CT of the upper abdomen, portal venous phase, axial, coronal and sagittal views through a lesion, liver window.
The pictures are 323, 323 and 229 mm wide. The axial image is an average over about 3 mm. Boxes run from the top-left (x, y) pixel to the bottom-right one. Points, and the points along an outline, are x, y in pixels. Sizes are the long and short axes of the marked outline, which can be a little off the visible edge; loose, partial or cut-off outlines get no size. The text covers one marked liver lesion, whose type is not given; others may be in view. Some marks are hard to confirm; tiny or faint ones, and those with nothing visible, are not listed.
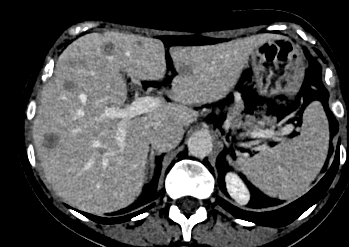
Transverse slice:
There is a round hypoattenuating lesion in the right lobe, measuring about 18 x 16 mm. It is hypoattenuating to the liver parenchyma by about 35 HU (75 versus 110 HU). Its edge follows 47,133 56,134 59,138 58,144 52,149 48,149 42,145 43,136.
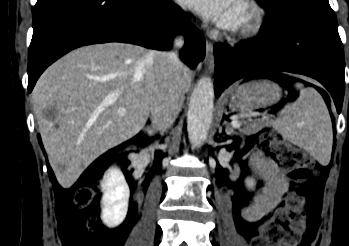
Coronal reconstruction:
16 x 15 mm. Its edge follows 49,105 55,106 58,110 58,115 54,120 48,120 44,118 42,115 42,110.
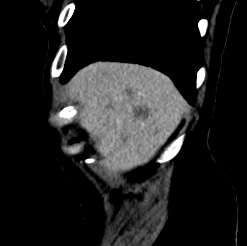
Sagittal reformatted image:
17 x 16 mm. Outline: 140,105 145,105 149,109 148,116 144,120 137,120 133,116 133,108 135,106.
Summary: The lesion spans 17 mm transverse, 16 mm anteroposterior and 22 mm craniocaudal, volume about 2.2 mL.